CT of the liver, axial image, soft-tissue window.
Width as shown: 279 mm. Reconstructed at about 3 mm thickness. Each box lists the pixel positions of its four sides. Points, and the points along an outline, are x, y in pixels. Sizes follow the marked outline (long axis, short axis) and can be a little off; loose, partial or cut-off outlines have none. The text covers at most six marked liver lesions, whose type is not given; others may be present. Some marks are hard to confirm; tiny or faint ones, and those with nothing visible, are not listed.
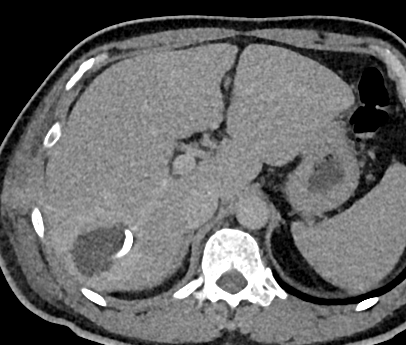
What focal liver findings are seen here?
A hypoattenuating focal lesion is seen in the right hepatic lobe, posteriorly.
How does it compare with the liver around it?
It measures about 15 HU against about 90 HU in the liver around it. It is heterogeneous, ranging from about -5 to 65 HU. It is well defined. It contains markedly hyperattenuating material (over 1000 HU) at (126, 239).
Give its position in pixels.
It lies at (97, 248).